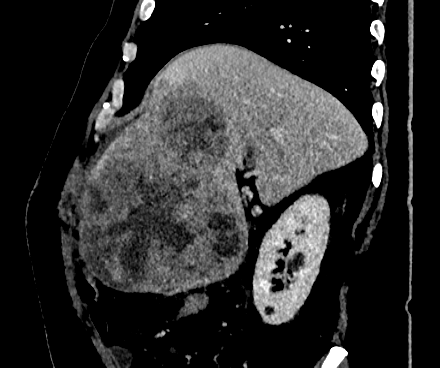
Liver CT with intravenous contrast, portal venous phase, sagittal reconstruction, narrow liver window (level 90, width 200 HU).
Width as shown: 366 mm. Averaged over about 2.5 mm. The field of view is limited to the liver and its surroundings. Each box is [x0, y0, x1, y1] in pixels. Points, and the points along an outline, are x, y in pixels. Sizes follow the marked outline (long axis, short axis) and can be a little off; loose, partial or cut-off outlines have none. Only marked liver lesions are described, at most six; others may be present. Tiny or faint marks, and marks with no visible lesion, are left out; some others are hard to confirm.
- Findings: This plane shows a large hypoattenuating lesion mainly in the right lobe, subcapsular.
- Appearance: It measures about 55 HU against about 95 HU in the liver around it. It is partially enhancing, ranging from about 15 to 85 HU.
- Position: (155, 221).
- Impression: Large hypoattenuating lesion mainly in the right lobe.